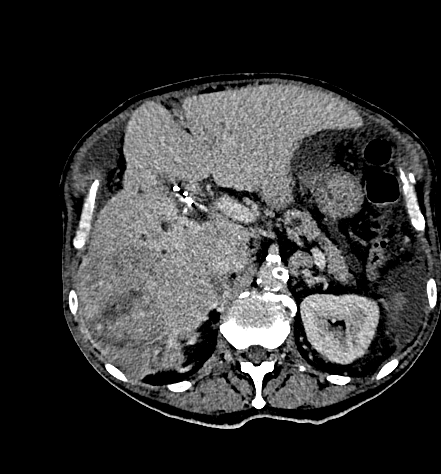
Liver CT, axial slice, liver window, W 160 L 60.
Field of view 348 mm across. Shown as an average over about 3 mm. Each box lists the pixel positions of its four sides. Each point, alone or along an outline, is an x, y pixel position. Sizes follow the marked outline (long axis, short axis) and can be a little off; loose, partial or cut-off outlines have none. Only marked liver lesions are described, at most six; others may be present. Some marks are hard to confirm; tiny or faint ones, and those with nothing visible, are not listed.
- Findings: This slice shows a large heterogeneous mass in the right liver lobe. This slice passes near its lower end.
- Appearance: It may consist of adjoining lesions.
- Position: (130, 258).
- Impression: Large heterogeneous mass in the right liver lobe.